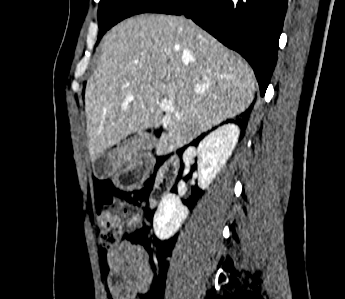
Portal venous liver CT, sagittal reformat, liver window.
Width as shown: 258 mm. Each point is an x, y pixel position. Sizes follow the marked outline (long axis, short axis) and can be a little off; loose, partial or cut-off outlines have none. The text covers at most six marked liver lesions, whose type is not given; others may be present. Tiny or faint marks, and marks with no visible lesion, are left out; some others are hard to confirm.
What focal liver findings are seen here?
Slightly hypoattenuating focal lesion in the right hepatic lobe, about 15 x 13 mm.
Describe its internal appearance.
Its attenuation is about 90 HU; the adjacent liver is about 105 HU.
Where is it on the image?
It lies at (189, 128).